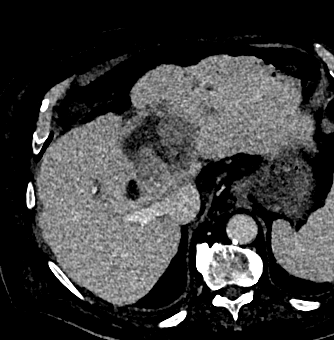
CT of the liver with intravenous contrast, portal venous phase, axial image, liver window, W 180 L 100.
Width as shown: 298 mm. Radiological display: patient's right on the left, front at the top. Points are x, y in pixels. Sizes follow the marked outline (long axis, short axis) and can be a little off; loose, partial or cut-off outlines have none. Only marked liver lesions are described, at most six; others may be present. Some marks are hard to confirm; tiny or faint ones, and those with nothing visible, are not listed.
- Findings: Two focal liver lesions are marked on this slice. (1) Rounded hypoattenuating lesion, 72 x 68 mm, in the liver, at (162, 145). (2) 18 x 13 mm oval hypoattenuating focal lesion in the right liver lobe, at (132, 192).
- Appearance: Lesion 1 is hypoattenuating to the liver parenchyma by about 35 HU (65 versus 100 HU). It enhances only in part, measuring from about 25 to 95 HU.
- Impression: Multiple liver lesions in both lobes, up to 7.2 cm here.